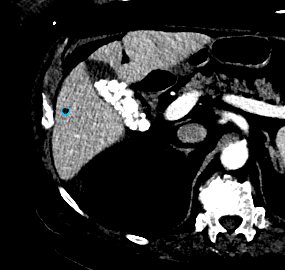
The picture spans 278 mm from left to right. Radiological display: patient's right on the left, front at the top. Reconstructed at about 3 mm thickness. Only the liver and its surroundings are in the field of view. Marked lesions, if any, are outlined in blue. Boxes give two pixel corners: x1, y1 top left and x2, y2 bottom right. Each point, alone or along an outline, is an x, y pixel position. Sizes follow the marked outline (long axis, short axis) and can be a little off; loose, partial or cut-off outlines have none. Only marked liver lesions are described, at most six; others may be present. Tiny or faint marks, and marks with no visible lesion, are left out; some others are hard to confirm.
CT abdomen, transverse slice, narrow liver window (level 100, width 160 HU).
On this image: This slice shows a hypoattenuating lesion in the right liver lobe, about 0.7 cm. At this size it is too small to characterize.
Conclusion: Hypoattenuating lesion, 7 mm, in the right liver lobe.